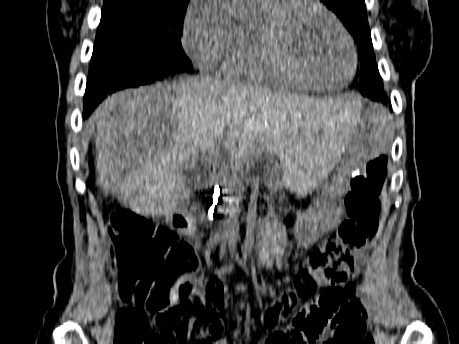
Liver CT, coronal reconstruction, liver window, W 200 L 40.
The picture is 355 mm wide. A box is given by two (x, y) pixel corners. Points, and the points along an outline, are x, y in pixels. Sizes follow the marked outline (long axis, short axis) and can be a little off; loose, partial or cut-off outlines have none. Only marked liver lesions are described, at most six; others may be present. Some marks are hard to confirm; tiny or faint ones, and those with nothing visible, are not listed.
- Findings: This plane shows a large lesion mostly in the right hepatic lobe.
- Appearance: It could be a cluster of lesions or two adjacent lesions that have merged.
- Position: It lies at (155, 130).
- Impression: Large lesion mostly in the right hepatic lobe on this plane.